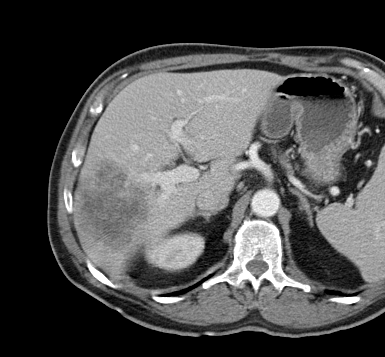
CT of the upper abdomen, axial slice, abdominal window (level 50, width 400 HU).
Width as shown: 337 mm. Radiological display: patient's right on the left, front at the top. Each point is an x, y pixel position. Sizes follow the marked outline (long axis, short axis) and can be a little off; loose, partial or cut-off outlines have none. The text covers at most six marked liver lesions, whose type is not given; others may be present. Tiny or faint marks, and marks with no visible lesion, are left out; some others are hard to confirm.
- Findings: Hypoattenuating lesion in the right liver lobe, about 81 by 64 mm.
- Appearance: It is hypoattenuating to the liver parenchyma by about 55 HU (50 versus 105 HU).
- Impression: Hypoattenuating lesion in the right liver lobe, 8.1 cm on this slice.